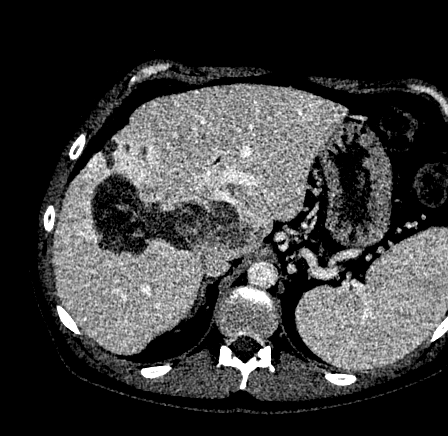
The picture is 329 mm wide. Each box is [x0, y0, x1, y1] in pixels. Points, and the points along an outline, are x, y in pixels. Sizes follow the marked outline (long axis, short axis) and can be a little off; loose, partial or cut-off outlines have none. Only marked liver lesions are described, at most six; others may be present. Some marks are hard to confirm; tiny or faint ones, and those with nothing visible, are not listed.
Liver CT, portal venous phase, axial image, liver window.
Description: This slice shows three marked areas that join into one lesion outside it. (1a) Hypoattenuating part in the liver, 120 by 56 mm overall, outline 113,174 128,179 144,203 155,206 163,213 184,203 197,201 203,195 226,202 250,225 250,238 239,250 217,246 199,250 182,249 159,236 148,239 146,247 138,253 103,248 95,228 92,199 96,187. (1b) Hypoattenuating, poorly enhancing part, 18 by 6 mm, in the right lobe, toward the front, outline 111,143 115,145 114,150 110,154 113,159 112,166 108,164 107,160 110,155 106,151 107,146. (1c) Hypoattenuating part, in the liver, at (143, 151). Part 1a is hypoattenuating to the liver parenchyma by about 70 HU (50 versus 120 HU). It enhances only in part, measuring from about 20 to 90 HU. It could be a cluster of lesions or two adjacent lesions that have merged. It is well defined.